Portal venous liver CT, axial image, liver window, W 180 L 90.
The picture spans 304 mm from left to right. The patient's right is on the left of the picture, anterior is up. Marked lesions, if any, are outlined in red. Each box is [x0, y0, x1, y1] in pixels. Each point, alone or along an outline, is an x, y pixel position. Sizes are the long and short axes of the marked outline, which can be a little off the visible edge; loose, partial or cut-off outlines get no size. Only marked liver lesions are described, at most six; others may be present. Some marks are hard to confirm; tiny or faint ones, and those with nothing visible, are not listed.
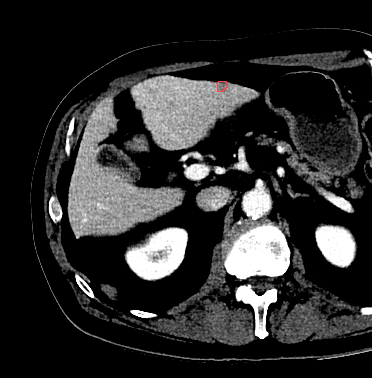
- Findings: Hypoattenuating focal lesion in the left liver lobe, about 9 x 7 mm. At this size it is too small to characterize.
- Impression: Hypoattenuating focal lesion, 9 mm, in the left liver lobe.